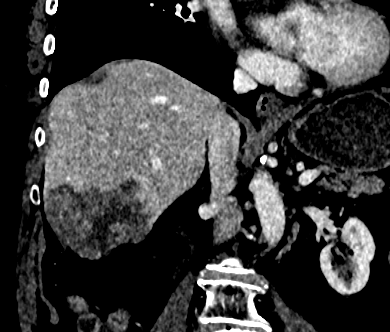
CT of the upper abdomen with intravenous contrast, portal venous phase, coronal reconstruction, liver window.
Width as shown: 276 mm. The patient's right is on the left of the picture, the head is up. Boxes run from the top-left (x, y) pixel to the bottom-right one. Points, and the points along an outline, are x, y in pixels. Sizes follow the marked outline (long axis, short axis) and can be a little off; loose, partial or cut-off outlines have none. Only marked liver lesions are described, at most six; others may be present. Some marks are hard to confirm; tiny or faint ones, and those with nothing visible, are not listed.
Findings: A hypoattenuating lesion is seen in the right hepatic lobe; it measures about 76 by 56 mm on this plane. It measures about 60 HU against about 110 HU in the liver around it. It enhances only in part, measuring from about 30 to 85 HU. It lies within (45, 180) to (148, 258).
Summary: Hypoattenuating lesion in the right hepatic lobe, up to 7.6 cm here.